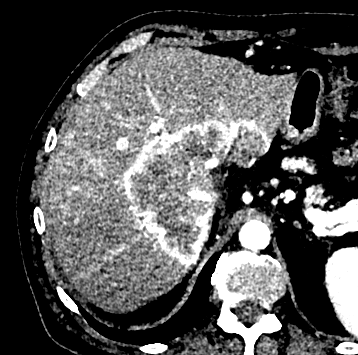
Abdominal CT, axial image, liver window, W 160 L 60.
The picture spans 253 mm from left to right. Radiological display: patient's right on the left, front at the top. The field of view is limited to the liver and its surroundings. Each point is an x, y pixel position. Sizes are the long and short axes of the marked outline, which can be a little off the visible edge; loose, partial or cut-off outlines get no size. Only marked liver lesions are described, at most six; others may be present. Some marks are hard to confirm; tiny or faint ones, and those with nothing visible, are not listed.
A large lesion is seen in the liver. It is heterogeneous, ranging from about 30 to 105 HU. Its outline is notched, as when neighboring lesions touch. Location on the image: (162, 186).